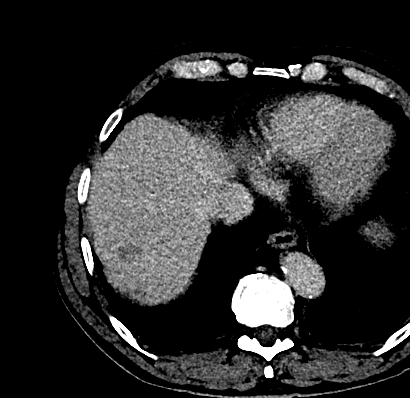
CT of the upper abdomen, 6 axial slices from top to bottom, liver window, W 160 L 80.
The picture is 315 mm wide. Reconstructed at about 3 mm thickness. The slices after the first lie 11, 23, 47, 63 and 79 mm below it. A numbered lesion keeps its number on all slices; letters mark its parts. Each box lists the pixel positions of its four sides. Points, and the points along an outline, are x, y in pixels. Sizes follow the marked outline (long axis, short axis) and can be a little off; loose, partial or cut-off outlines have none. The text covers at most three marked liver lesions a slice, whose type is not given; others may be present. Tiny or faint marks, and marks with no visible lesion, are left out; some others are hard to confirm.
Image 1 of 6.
(1) This slice shows an ovoid hypoattenuating lesion in the right hepatic lobe, about 16 x 11 mm. It is hypoattenuating to the liver parenchyma by about 20 HU (65 versus 85 HU). Position: left=118, top=245, right=139, bottom=259.
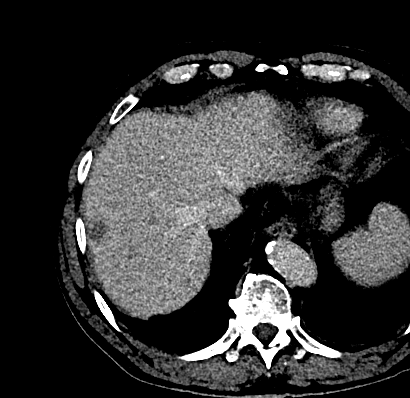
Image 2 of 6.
(2) This slice shows a rounded hypoattenuating lesion in the right lobe, about 18 x 16 mm. Its attenuation is about 55 HU; the adjacent liver is about 85 HU. Position: left=88, top=219, right=108, bottom=242.
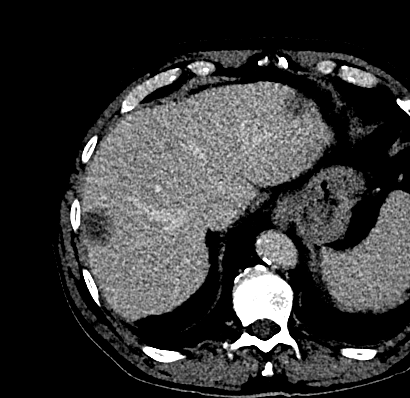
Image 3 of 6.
This slice shows two marked liver lesions. (2) 30 x 25 mm round hypoattenuating lesion in the right hepatic lobe, within left=82, top=208, right=113, bottom=245. (3) Round hypoattenuating lesion, 18 x 15 mm, in the left liver lobe, within left=285, top=96, right=306, bottom=116. Lesion 2 is hypoattenuating to the liver parenchyma by about 45 HU (40 versus 85 HU).
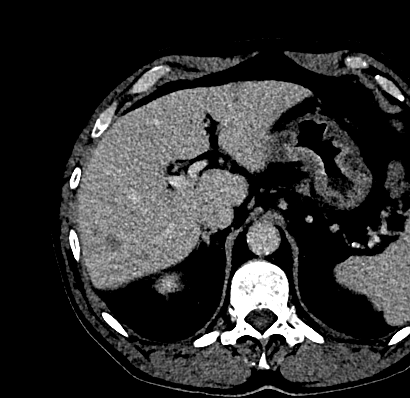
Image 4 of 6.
(4) A hypoattenuating focal lesion is seen in the right liver lobe; it measures about 14 x 10 mm on this slice. Its attenuation is about 60 HU; the adjacent liver is about 85 HU. Position: left=106, top=235, right=121, bottom=250.
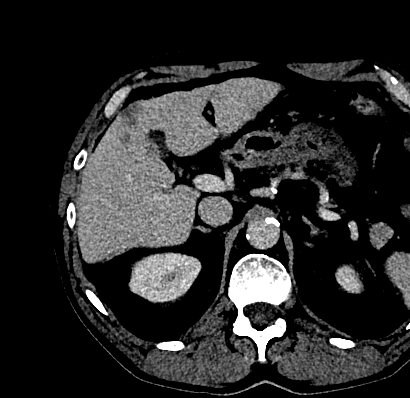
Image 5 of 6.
This slice shows at least two marked liver lesions. (5) 17 x 13 mm oval hypoattenuating lesion in the right liver lobe, within left=122, top=106, right=139, bottom=126. (6) 8 mm hypoattenuating focal lesion in the right liver lobe, within left=120, top=133, right=130, bottom=143. At this size, lesion 6 is too small to characterize. Lesion 5 is hypoattenuating to the liver parenchyma by about 25 HU (60 versus 85 HU).
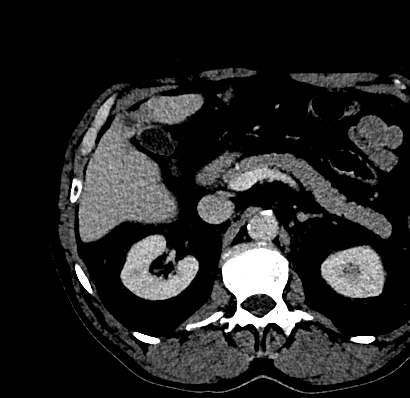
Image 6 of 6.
(5) There is a hypoattenuating lesion in the right lobe. It is hypoattenuating to the liver parenchyma by about 35 HU (35 versus 70 HU). Location on the image: (130, 121).
Conclusion: Six marked liver lesions are seen on these slices in both lobes. The largest has a longest axial diameter of 30 mm over all slices, spans 31 mm from top to bottom and holds about 11 mL.